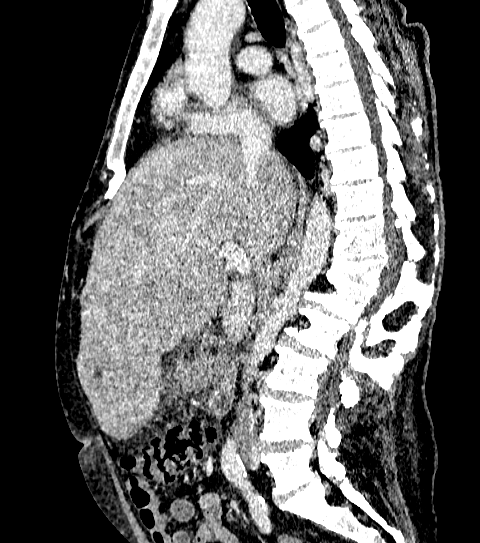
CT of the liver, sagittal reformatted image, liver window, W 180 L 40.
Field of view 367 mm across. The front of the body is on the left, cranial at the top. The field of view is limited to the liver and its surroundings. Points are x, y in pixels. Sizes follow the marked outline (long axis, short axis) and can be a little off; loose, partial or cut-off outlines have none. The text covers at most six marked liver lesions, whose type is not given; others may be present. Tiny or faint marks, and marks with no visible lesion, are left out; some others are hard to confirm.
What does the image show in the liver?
There is a hypoattenuating lesion in the left liver lobe, measuring about 8 mm. At this size it is too small to characterize.
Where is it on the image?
Location on the image: (97, 372).